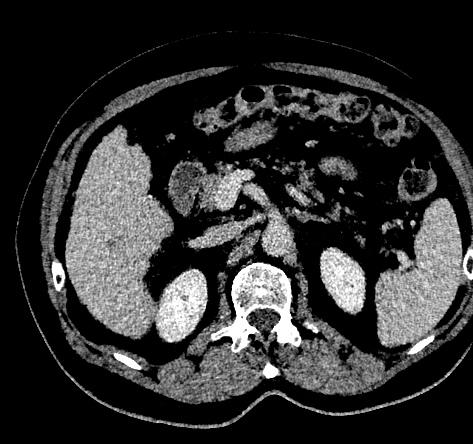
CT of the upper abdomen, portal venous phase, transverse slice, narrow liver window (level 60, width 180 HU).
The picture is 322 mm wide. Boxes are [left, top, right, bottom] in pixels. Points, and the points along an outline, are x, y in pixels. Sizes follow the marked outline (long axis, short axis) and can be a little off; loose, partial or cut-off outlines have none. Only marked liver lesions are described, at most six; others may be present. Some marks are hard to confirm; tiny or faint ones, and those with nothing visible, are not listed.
This slice shows a round poorly enhancing, hypoattenuating focal lesion in the right liver lobe. This slice passes near its upper end. Its attenuation is about 50 HU; the adjacent liver is about 80 HU. Position: (111, 245).